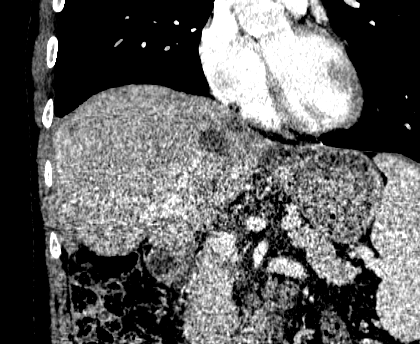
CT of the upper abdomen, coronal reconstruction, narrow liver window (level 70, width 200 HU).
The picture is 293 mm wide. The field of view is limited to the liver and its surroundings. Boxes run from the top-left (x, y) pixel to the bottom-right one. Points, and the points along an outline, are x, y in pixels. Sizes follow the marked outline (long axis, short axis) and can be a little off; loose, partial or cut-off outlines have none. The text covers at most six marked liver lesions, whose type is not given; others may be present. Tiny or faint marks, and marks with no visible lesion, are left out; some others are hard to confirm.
{"findings": "This plane shows four marked liver lesions. (1) Hypoattenuating focal lesion, 24 x 18 mm, in the liver, within (199, 128) to (229, 155). (2) Hypoattenuating lesion, 13 x 10 mm, in the liver, within (227, 118) to (244, 132). (3) Hypoattenuating focal lesion in the liver, at (214, 187). (4) Hypoattenuating focal lesion, in the right liver lobe, at (73, 127).", "appearance": "Lesion 1 measures about 30 HU against about 85 HU in the liver around it.", "impression": "Multiple liver lesions, up to 2.4 cm here. All are hypoattenuating to the liver."}